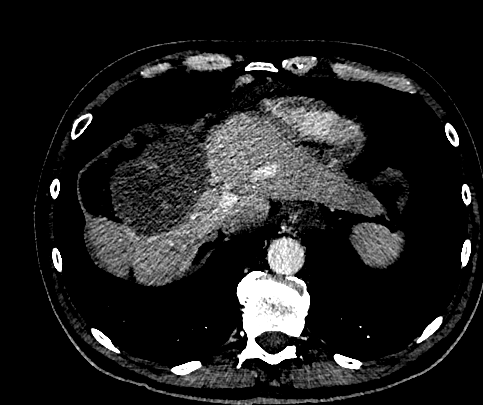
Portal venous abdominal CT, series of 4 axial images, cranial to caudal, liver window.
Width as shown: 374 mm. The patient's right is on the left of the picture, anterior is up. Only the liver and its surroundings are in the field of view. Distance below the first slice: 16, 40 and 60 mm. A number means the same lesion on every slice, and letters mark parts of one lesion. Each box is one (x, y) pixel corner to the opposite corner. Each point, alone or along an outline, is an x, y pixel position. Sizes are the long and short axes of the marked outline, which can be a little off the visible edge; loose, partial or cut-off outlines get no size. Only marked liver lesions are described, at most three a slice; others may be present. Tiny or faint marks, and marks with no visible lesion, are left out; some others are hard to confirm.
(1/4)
(1) A poorly enhancing, hypoattenuating mass lesion is seen mainly in the right lobe, subcapsular; it measures about 88 x 68 mm on this slice. Its attenuation is about 40 HU; the adjacent liver is about 90 HU. Position: (111, 130) to (208, 236).
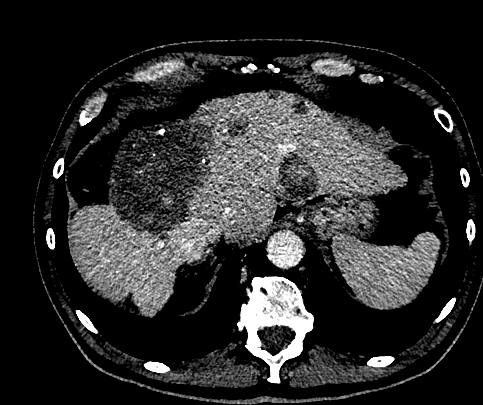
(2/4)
At least five marked liver lesions are seen on this slice. (1) 94 x 68 mm ovoid hypoattenuating lesion mostly in the right hepatic lobe, subcapsular, within (110, 122) to (203, 235). (2) 36 x 28 mm hypoattenuating mass in the left liver lobe, within (279, 153) to (317, 197). (3) Ovoid poorly enhancing, hypoattenuating lesion, 18 x 14 mm, in the left hepatic lobe, within (228, 117) to (248, 136). Lesion 1 is hypoattenuating to the liver parenchyma by about 55 HU (40 versus 95 HU). It contains markedly hyperattenuating material (over 500 HU) at (161, 129).
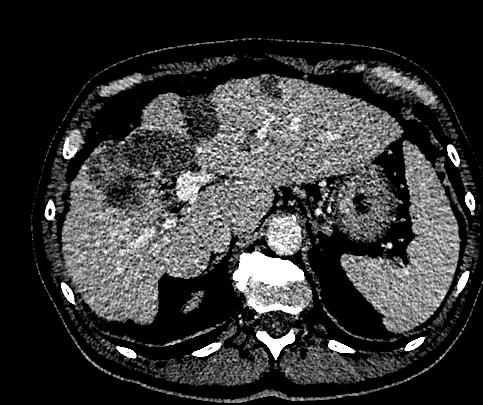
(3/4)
This slice shows two marked liver lesions. (1) Hypoattenuating, poorly enhancing mass, 114 x 54 mm overall, mainly in the right lobe, subcapsular, outline 191,94 203,94 214,105 211,134 188,143 191,158 184,165 167,171 154,169 152,185 138,205 129,209 110,206 103,190 86,171 92,152 105,141 123,143 141,130 186,139 181,108. (4) 21 x 18 mm rounded hypoattenuating, poorly enhancing focal lesion in the left lobe, within (260, 76) to (281, 101). Lesion 1 is hypoattenuating to the liver parenchyma by about 40 HU (50 versus 90 HU). Its outline is notched, as when neighboring lesions touch.
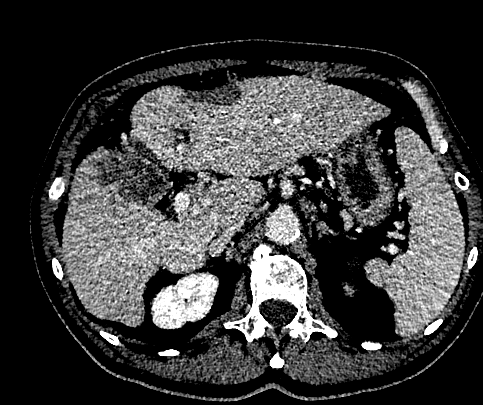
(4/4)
One marked liver lesion appears as two separate parts on this slice. (1a) Large hypoattenuating, poorly enhancing part in the right hepatic lobe, at (134, 179). (1b) Poorly enhancing, hypoattenuating part, 43 x 17 mm, mostly in the left hepatic lobe, subcapsular, within (185, 82) to (240, 104). Part 1a is hypoattenuating to the liver parenchyma by about 40 HU (50 versus 90 HU).
Conclusion: Five marked liver lesions are seen on these slices in both lobes.